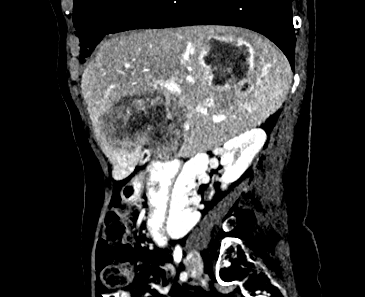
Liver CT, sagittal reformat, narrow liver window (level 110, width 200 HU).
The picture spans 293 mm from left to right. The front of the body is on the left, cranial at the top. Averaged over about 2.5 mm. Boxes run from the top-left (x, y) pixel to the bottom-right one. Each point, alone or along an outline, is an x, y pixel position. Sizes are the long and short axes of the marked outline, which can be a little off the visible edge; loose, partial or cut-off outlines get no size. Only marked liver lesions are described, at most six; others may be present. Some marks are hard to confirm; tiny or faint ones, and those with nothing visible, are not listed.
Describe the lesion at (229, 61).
Hypoattenuating lesion in the right hepatic lobe. It measures about 55 HU against about 125 HU in the liver around it. Its attenuation is heterogeneous, from about 30 to 110 HU. It is well defined.
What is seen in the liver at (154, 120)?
Hypoattenuating mass lesion in the liver, about 71 by 58 mm. Its attenuation is about 85 HU; the adjacent liver is about 135 HU. Its attenuation is heterogeneous, from about 45 to 125 HU.